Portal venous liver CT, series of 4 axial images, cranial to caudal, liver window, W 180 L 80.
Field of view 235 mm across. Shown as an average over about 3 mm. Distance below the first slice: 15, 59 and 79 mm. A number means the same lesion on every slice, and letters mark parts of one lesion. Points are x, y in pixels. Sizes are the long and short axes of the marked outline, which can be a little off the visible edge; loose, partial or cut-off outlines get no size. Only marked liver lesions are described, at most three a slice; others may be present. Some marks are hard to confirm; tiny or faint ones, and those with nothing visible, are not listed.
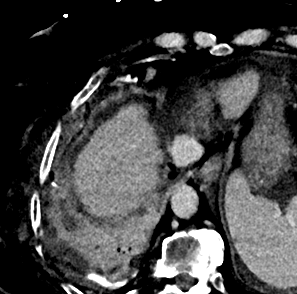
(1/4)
No liver lesion is outlined on this slice.
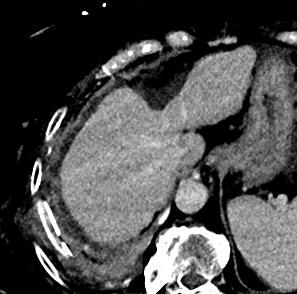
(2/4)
No marked lesion here.
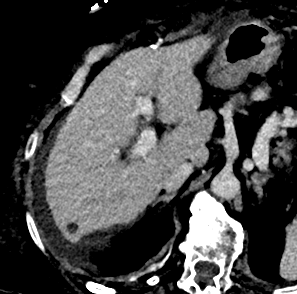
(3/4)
(1) There is a round hypoattenuating lesion in the right lobe, measuring about 10 x 9 mm. Its attenuation is about 25 HU; the adjacent liver is about 90 HU. It is well circumscribed. Location on the image: (72, 228).
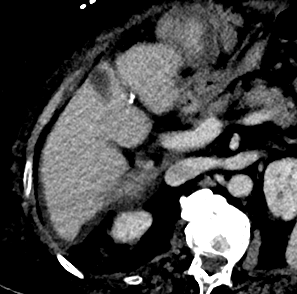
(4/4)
(2) An ovoid poorly enhancing, hypoattenuating focal lesion is seen in the right lobe; it measures about 27 x 17 mm on this slice. Its attenuation is about 45 HU; the adjacent liver is about 95 HU.
IMPRESSION: The scan holds two marked liver lesions in the right lobe. The largest is 2.5 x 2.8 x 2.3 cm in extent (transverse x anteroposterior x craniocaudal), about 6.5 mL.